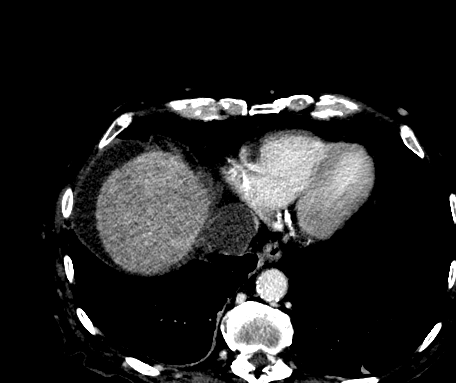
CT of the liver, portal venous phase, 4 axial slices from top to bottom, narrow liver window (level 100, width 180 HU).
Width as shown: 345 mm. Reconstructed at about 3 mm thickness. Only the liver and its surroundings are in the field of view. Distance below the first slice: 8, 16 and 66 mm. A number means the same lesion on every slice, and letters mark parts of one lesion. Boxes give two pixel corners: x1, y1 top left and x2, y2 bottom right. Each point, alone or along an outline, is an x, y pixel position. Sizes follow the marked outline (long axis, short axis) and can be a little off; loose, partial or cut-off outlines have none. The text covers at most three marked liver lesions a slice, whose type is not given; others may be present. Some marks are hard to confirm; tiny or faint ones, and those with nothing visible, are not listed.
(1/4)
(1) This slice shows an ovoid poorly enhancing, hypoattenuating mass in the liver, subcapsular, about 42 x 30 mm. Its attenuation is about 45 HU; the adjacent liver is about 100 HU. Location on the image: x1=203 y1=204 x2=251 y2=253.
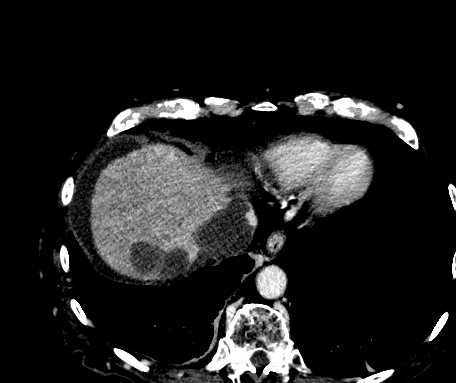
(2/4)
One marked liver lesion appears as two separate parts on this slice. (1a) 53 x 37 mm oval poorly enhancing, hypoattenuating part in the liver, abutting the liver capsule, within x1=196 y1=198 x2=251 y2=259. (1b) 46 x 25 mm poorly enhancing, hypoattenuating part in the right hepatic lobe, toward the back, within x1=131 y1=242 x2=189 y2=279. Part 1a's attenuation is about 45 HU; the adjacent liver is about 110 HU.
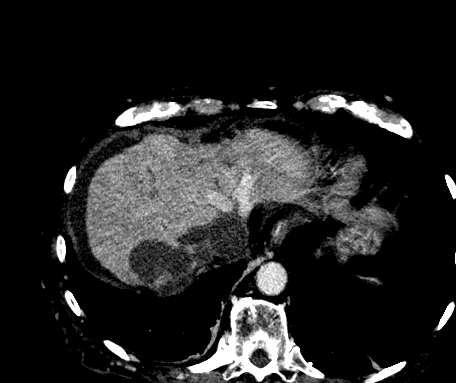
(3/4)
(1) This slice shows a hypoattenuating, poorly enhancing lesion in the liver, about 96 x 45 mm overall. It is hypoattenuating to the liver parenchyma by about 60 HU (45 versus 105 HU). It could be a cluster of lesions or two adjacent lesions that have merged. Its outline runs through 237,200 241,205 237,215 246,228 246,245 238,257 217,258 199,266 193,244 188,243 184,246 194,256 191,278 173,292 143,281 132,270 129,256 141,242 177,246 176,238 189,229 212,224.
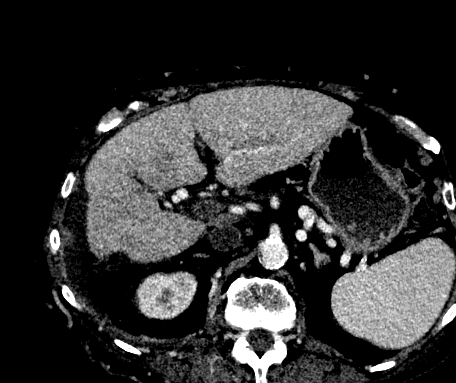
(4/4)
No liver lesion is outlined on this slice.
Summary: Marked liver lesions in both lobes; areas that are separate on one slice join above or below it.